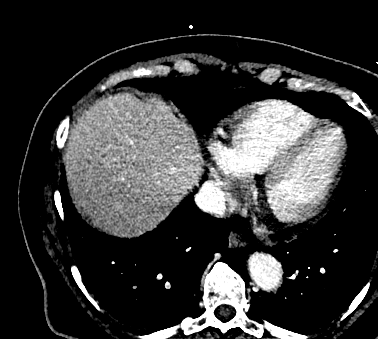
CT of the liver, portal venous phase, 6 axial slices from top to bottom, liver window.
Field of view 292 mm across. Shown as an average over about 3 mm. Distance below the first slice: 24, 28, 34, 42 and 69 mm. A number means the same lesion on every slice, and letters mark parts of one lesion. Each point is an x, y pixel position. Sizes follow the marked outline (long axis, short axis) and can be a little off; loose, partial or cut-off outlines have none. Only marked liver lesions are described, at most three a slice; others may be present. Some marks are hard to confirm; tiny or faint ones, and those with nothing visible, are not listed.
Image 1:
No liver lesion is outlined on this slice. The liver measures about 90 HU.
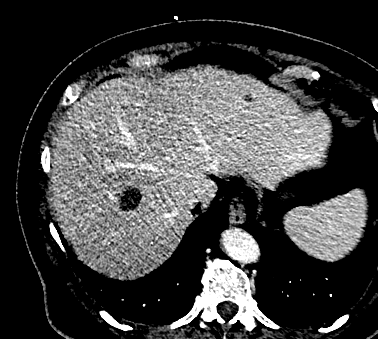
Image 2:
Two focal liver lesions are marked on this slice. (1) Hypoattenuating focal lesion, 1.9 x 1.5 cm, in the right hepatic lobe, at (131, 197). (2) Hypoattenuating lesion, 0.6 cm, in the left liver lobe, at (248, 98). At this size, lesion 2 is too small to characterize. Lesion 1 is hypoattenuating to the liver parenchyma by about 85 HU (5 versus 90 HU). It is well circumscribed.
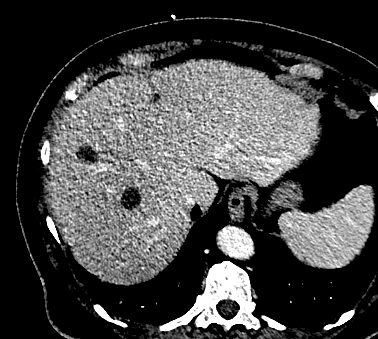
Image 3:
Three marked liver lesions are seen on this slice. (1) Rounded hypoattenuating lesion, 1.7 x 1.5 cm, in the right hepatic lobe, at (131, 198). (3) Hypoattenuating focal lesion, 1.5 x 1.2 cm, in the right liver lobe, at (87, 153). (4) Hypoattenuating lesion, 0.8 x 0.6 cm, in the liver, at (156, 96). Lesion 4 is too small to characterize. Lesion 1 measures about 5 HU against about 85 HU in the liver around it. It is well defined.
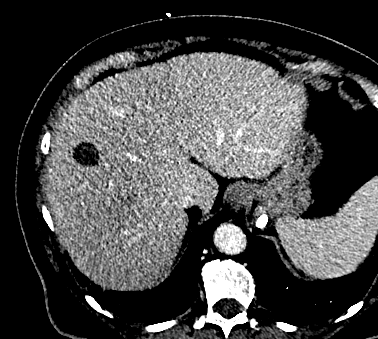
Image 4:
(3) A rounded hypoattenuating focal lesion is seen in the right lobe; it measures about 2.0 x 1.8 cm on this slice. It measures about 5 HU against about 90 HU in the liver around it.
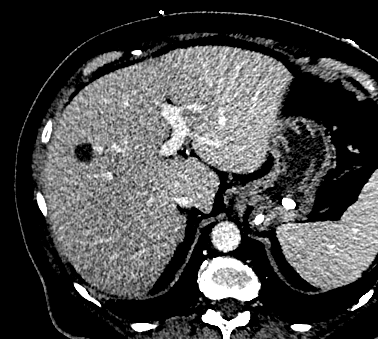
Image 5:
(3) A rounded hypoattenuating focal lesion is seen in the right hepatic lobe; it measures about 1.5 x 1.5 cm on this slice. It measures about 5 HU against about 85 HU in the liver around it. Its margin is well defined.
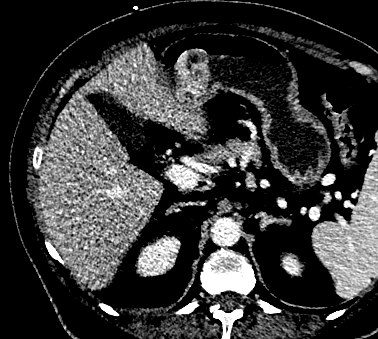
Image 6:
No liver lesion is outlined on this slice. Liver attenuation is about 85 HU.
Summary: Four marked liver lesions are seen on these slices in both lobes. The largest has a longest axial diameter of 20 mm over all slices, spans 25 mm from top to bottom and holds about 4.2 mL.